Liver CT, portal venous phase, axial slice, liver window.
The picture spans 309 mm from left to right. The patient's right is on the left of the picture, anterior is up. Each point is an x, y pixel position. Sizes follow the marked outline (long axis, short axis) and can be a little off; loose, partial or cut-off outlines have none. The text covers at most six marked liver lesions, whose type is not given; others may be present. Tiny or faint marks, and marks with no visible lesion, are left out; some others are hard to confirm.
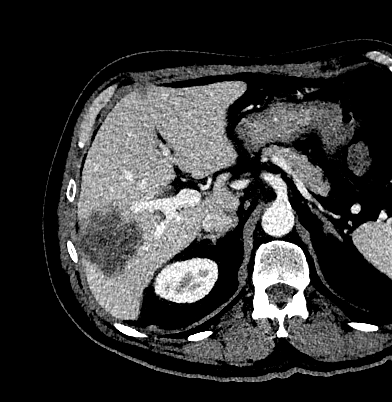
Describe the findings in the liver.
There is a rounded poorly enhancing, hypoattenuating lesion in the right hepatic lobe, measuring about 58 x 53 mm.
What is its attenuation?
It measures about 50 HU against about 110 HU in the liver around it.